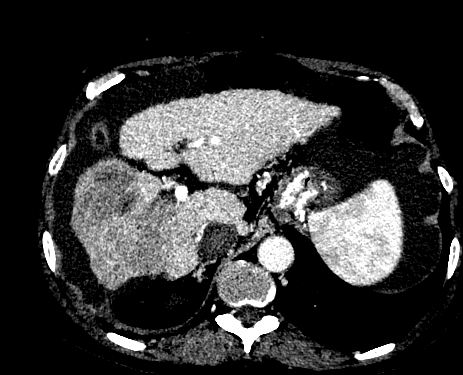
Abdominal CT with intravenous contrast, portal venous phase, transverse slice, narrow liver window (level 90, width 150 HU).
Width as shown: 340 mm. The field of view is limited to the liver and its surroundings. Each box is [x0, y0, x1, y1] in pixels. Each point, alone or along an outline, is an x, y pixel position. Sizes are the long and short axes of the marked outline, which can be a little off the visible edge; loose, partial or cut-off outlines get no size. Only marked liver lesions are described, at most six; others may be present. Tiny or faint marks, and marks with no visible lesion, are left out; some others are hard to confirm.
On this image: This slice shows two marked liver lesions. (1) 5.2 x 4.2 cm hypoattenuating lesion in the right liver lobe, outline 110,162 119,162 134,172 136,177 136,184 139,189 139,201 132,210 123,215 116,215 95,224 87,224 77,213 78,191 80,183 89,170 98,165. (2) Slightly hypoattenuating mass in the right lobe, at (148, 246). Lesion 1 measures about 85 HU against about 105 HU in the liver around it.
Impression: Multiple liver lesions in the right lobe.